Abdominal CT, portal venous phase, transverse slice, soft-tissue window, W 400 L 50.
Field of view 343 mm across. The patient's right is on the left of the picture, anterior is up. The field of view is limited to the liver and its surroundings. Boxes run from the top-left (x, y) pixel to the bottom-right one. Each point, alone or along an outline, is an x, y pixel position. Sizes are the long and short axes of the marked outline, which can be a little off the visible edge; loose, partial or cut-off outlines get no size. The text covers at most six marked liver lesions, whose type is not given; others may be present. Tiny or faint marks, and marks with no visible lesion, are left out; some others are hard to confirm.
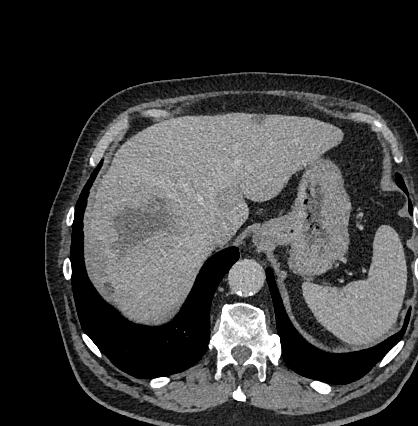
FINDINGS: Three marked liver lesions are seen on this slice. (1) Large lesion with heterogeneous enhancement, mainly in the right lobe, at (140, 252). (2) 24 x 20 mm hypoattenuating focal lesion in the left liver lobe, outline 226,187 238,188 240,191 240,198 236,206 229,211 223,212 217,207 214,198 219,190. (3) Hypoattenuating lesion, 12 x 9 mm, in the left liver lobe, subcapsular, outline 255,114 262,114 265,117 263,123 256,124 252,121 251,117. Lesion 1 enhances only in part, measuring from about 20 to 95 HU.
Impression: Multiple liver lesions in both lobes.